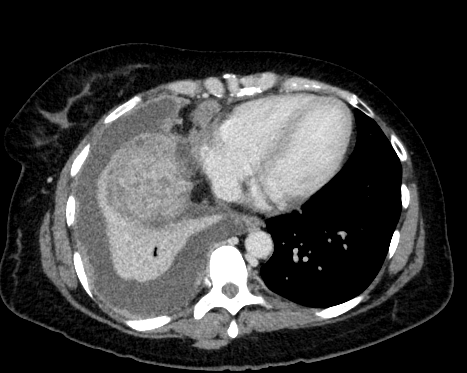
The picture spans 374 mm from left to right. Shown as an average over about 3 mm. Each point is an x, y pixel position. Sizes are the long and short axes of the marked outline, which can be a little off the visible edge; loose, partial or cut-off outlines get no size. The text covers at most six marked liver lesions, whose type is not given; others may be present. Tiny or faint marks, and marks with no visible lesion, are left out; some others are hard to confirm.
Portal venous CT of the liver, axial slice, abdominal window (level 50, width 350 HU).
{"findings": "This slice shows two marked areas that join into one lesion outside it. (1a) Large heterogeneously enhancing part mostly in the right hepatic lobe, at (133, 186). This slice passes near its upper end. (1b) Part, in the liver, at (139, 152). This slice passes near its upper end."}